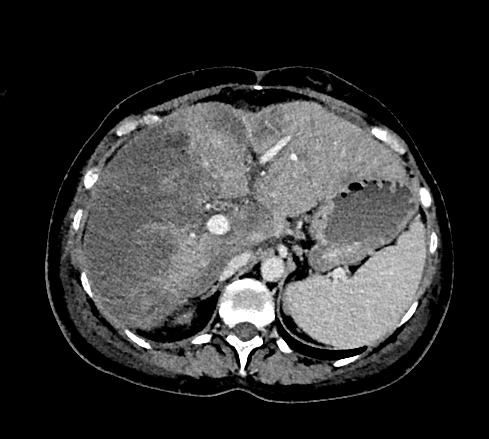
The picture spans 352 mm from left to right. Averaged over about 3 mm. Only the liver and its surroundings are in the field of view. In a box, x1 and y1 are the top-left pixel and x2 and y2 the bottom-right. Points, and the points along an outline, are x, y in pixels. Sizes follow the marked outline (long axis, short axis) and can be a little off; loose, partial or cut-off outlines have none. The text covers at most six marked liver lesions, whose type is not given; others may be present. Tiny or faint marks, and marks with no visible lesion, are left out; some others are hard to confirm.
CT of the liver, axial image, narrow liver window (level 50, width 200 HU).
- Findings: This slice shows three marked areas, which belong to two liver lesions. (1) Large hypoattenuating mass lesion mainly in the right lobe, at (152, 178). (2a) Hypoattenuating part, in the left liver lobe, at (271, 121). (2b) Hypoattenuating part, in the left lobe, at (229, 123).
- Appearance: Lesion 1 is hypoattenuating to the liver parenchyma by about 20 HU (30 versus 50 HU). It could be a cluster of lesions or two adjacent lesions that have merged.
- Impression: Multiple liver lesions in both lobes. All are hypoattenuating to the liver.